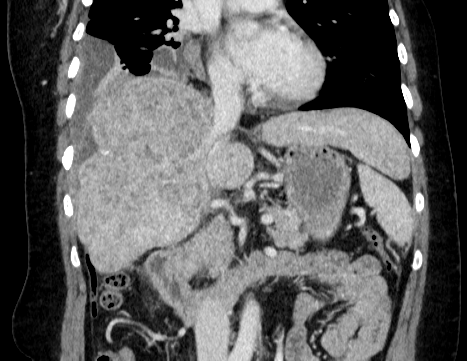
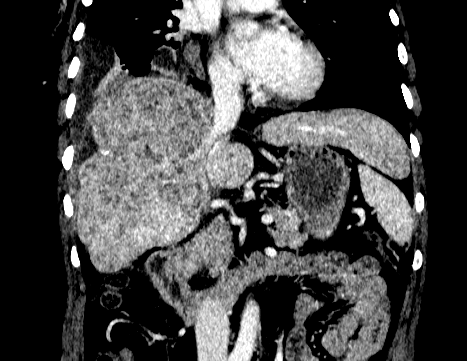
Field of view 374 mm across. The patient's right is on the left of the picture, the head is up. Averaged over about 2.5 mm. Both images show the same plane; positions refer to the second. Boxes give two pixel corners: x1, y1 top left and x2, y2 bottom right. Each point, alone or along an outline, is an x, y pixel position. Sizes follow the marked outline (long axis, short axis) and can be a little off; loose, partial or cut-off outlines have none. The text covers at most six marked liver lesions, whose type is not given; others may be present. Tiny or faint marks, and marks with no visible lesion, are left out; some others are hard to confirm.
CT of the liver with intravenous contrast, portal venous phase, coronal reformat, soft-tissue window, then liver window.
On this image: One marked liver lesion appears as three separate parts on this plane. (1a) Large mildly hypoattenuating part in the liver, at (179, 119). (1b) Slightly hypoattenuating part in the right lobe, at (112, 182). (1c) Faintly hypoattenuating part in the right liver lobe, at (85, 211). Part 1a measures about 95 HU against about 105 HU in the liver around it. It could be a cluster of lesions or two adjacent lesions that have merged.